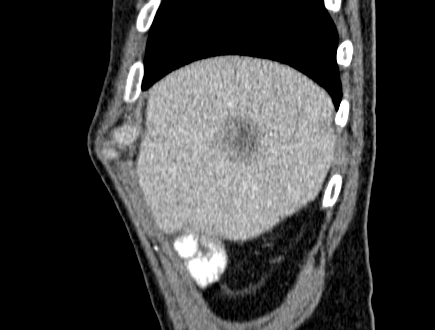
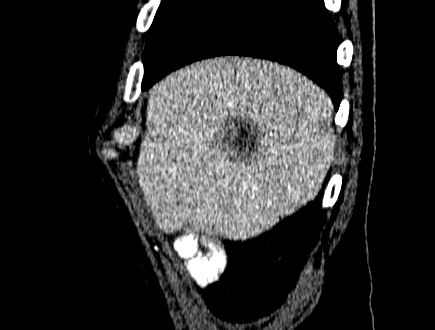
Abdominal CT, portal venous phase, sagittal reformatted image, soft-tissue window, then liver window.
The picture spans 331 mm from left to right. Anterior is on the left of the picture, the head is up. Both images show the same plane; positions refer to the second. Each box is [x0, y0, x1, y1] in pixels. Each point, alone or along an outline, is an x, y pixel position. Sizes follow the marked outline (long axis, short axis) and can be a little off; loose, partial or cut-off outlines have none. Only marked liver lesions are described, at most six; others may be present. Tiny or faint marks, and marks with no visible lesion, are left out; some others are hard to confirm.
Findings: This plane shows a hypoattenuating mass in the right hepatic lobe, about 40 by 34 mm. It measures about 65 HU against about 115 HU in the liver around it. It enhances only in part, measuring from about 25 to 95 HU. Position: [215, 115, 262, 162].
IMPRESSION: Hypoattenuating mass in the right hepatic lobe, 4.0 cm on this plane.